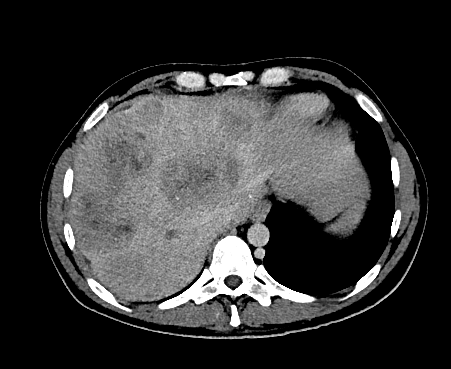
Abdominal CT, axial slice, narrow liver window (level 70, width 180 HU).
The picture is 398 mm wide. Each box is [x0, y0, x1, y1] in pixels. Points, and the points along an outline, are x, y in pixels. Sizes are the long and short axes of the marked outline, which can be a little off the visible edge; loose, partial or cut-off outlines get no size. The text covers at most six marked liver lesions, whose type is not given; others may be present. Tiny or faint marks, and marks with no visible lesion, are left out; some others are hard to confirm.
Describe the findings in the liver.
There are at least four marked areas on this slice; they are parts of at least three liver lesions. (1a) Large heterogeneous part, mostly in the right hepatic lobe, at (119, 169). (1b) Oval mildly hypoattenuating part, 75 by 53 mm, in the liver, within [160, 146, 242, 209]. (2) Rounded faintly hypoattenuating mass, in the left liver lobe, at (237, 119). It is larger on the slices below. (3) Hypoattenuating lesion, 8 by 6 mm, in the right liver lobe, within [167, 231, 174, 237]. Lesion 3 is too small to characterize.